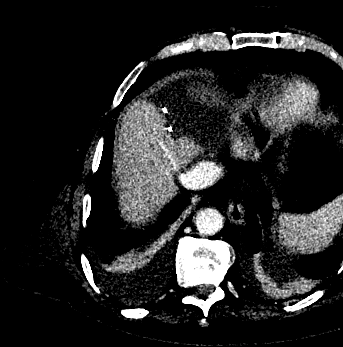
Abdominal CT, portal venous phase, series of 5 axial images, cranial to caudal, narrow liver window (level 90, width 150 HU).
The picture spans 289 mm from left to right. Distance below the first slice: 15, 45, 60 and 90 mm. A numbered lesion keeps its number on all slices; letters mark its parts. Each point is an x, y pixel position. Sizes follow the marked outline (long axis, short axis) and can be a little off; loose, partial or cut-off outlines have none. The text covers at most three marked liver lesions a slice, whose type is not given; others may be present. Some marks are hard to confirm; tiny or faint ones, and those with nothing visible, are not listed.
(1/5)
No marked lesion here. Liver attenuation is about 100 HU.
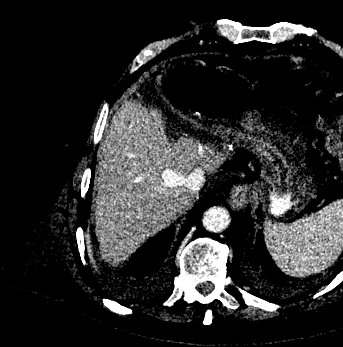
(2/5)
No marked lesion here. Liver attenuation is about 95 HU.
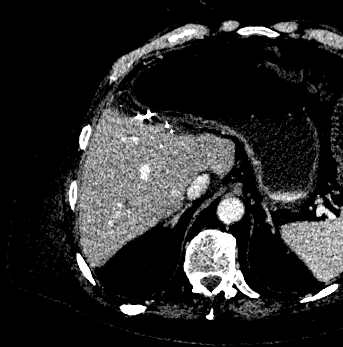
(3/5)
No liver lesion is outlined on this slice. Liver attenuation is about 100 HU.
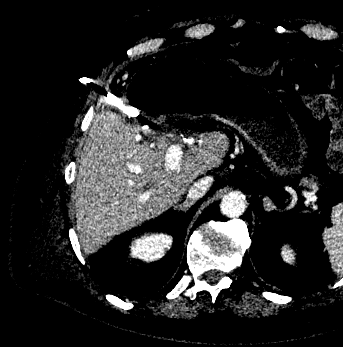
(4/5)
No liver lesion is outlined on this slice. The liver measures about 95 HU.
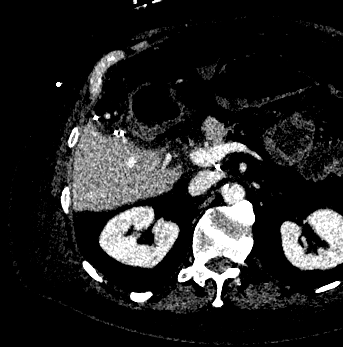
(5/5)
No liver lesion is outlined on this slice. The liver measures about 100 HU.
IMPRESSION: No liver lesion was marked on any slice.